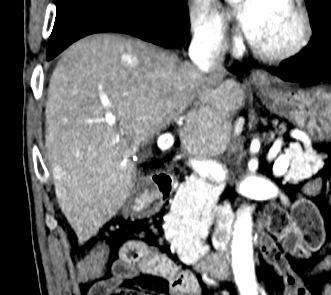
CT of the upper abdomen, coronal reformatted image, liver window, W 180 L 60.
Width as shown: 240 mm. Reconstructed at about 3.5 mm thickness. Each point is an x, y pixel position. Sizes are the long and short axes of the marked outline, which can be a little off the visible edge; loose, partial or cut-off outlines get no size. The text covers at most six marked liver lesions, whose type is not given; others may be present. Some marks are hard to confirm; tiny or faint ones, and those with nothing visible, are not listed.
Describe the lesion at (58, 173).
Hyperattenuating lesion in the right lobe, about 12 by 8 mm. Its attenuation is about 120 HU; the adjacent liver is about 90 HU.
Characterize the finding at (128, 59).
Oval hyperattenuating focal lesion in the right hepatic lobe, about 14 by 8 mm. It is hyperattenuating to the liver parenchyma by about 50 HU (125 versus 75 HU).